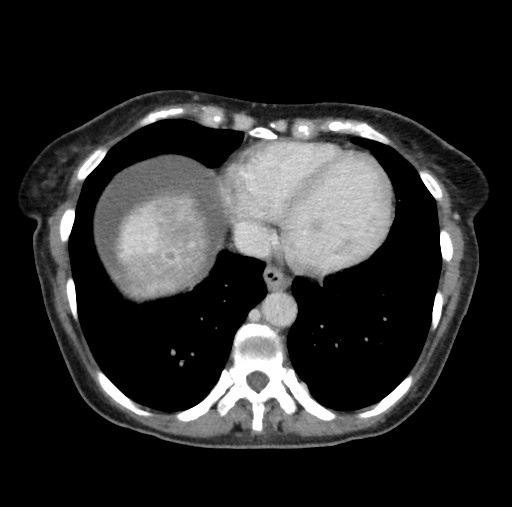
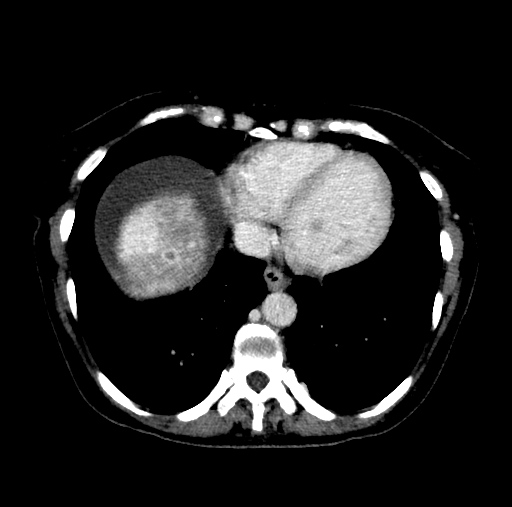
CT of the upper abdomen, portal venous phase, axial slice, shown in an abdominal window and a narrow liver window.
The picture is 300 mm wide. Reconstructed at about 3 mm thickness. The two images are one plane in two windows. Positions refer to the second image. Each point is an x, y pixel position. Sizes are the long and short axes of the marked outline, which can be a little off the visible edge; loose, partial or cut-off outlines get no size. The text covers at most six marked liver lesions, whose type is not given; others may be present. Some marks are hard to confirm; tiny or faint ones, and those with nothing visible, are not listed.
Description: Two marked liver lesions are seen on this slice. (1) Hypoattenuating lesion in the liver, at (181, 231). It is larger on the slices below. (2) Hypoattenuating lesion, 0.4 cm, in the right liver lobe, at (170, 255). At this size, lesion 2 is too small to characterize. Lesion 1 measures about 80 HU against about 100 HU in the liver around it.
Conclusion: Two liver lesions on this slice.